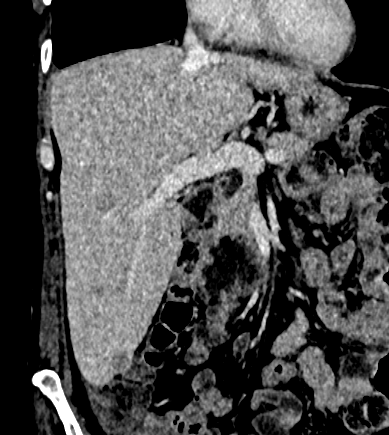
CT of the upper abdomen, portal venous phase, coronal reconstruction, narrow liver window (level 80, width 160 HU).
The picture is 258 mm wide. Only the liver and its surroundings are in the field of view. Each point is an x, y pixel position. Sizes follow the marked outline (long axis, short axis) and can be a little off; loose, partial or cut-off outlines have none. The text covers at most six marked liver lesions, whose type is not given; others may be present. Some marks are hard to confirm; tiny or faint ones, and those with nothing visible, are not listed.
Description: This plane shows at least two marked liver lesions. (1) Round hypoattenuating lesion, 13 x 11 mm, in the right liver lobe, at (120, 359). (2) Hypoattenuating lesion, 8 mm, in the right liver lobe, at (97, 290). At this size, lesion 2 is too small to characterize. Lesion 1 measures about 70 HU against about 100 HU in the liver around it.
IMPRESSION: Multiple liver lesions in the right lobe, up to 1.3 cm here.